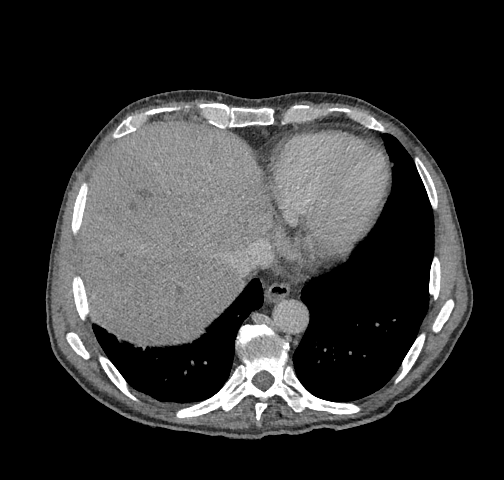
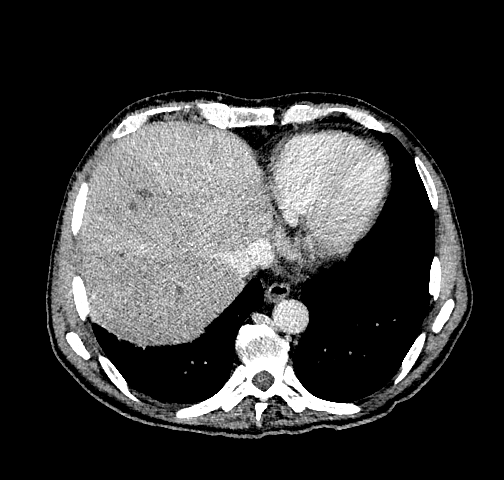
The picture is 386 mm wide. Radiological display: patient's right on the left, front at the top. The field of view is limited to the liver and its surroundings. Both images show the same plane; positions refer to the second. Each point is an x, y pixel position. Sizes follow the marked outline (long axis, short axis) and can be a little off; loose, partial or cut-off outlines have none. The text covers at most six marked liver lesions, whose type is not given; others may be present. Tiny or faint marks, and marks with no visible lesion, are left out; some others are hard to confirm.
Liver CT, axial slice, soft-tissue window, then liver window.
At least two marked liver lesions are seen on this slice. (1) Mildly hypoattenuating lesion, mainly in the right lobe, at (142, 197). (2) Hypoattenuating lesion, in the right lobe, at (179, 290). This slice passes near its lower end. Lesion 1's attenuation is about 50 HU; the adjacent liver is about 65 HU.